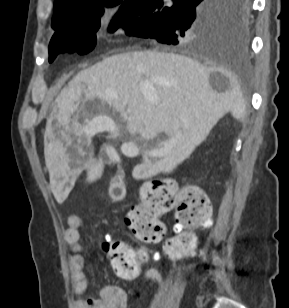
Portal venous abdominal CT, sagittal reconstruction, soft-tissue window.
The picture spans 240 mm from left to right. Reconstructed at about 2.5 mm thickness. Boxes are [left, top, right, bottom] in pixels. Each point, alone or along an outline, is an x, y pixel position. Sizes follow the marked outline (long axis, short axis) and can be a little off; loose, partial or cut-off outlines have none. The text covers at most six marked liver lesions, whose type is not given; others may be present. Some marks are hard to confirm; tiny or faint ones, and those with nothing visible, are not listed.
On this image: Two marked liver lesions are seen on this plane. (1) Large hypoattenuating mass, in the liver, at (70, 137). (2) Hypoattenuating focal lesion in the right liver lobe, toward the back, at (219, 82). This plane passes near its edge. Lesion 1's attenuation is about 45 HU; the adjacent liver is about 95 HU. It is partially enhancing, ranging from about 15 to 85 HU. Its outline is notched, as when neighboring lesions touch.
Summary: Two liver lesions on this plane.